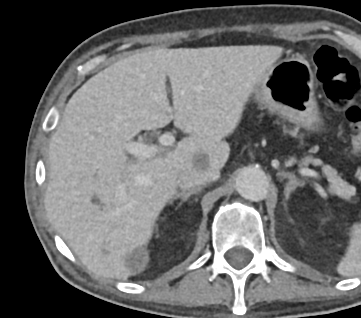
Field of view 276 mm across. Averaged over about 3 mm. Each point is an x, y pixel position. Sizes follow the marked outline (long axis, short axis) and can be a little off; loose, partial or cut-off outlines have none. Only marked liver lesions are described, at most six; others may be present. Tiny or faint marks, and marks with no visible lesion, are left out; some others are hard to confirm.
Portal venous abdominal CT, transverse slice, soft-tissue window.
Description: At least three marked liver lesions are seen on this slice. (1) 21 x 18 mm round poorly enhancing, hypoattenuating lesion in the right liver lobe, toward the back, at (135, 260). (2) Rounded poorly enhancing, hypoattenuating lesion, 16 x 15 mm, in the liver, at (201, 162). (3) Hypoattenuating focal lesion in the right hepatic lobe, at (95, 200). Lesion 1 is hypoattenuating to the liver parenchyma by about 60 HU (45 versus 105 HU).
Impression: Multiple liver lesions, up to 2.1 cm here. All are hypoattenuating to the liver.